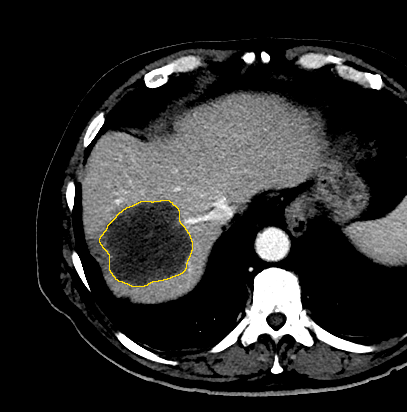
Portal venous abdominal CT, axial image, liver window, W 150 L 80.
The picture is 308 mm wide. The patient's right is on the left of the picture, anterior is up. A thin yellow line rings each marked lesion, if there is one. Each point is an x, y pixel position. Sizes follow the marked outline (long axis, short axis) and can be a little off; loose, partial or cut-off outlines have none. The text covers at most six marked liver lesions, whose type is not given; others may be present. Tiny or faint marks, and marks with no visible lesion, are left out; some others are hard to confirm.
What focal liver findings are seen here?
A rounded hypoattenuating lesion is seen in the right hepatic lobe; it measures about 7.1 x 6.6 cm on this slice.
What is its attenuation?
Its attenuation is about 30 HU; the adjacent liver is about 85 HU.